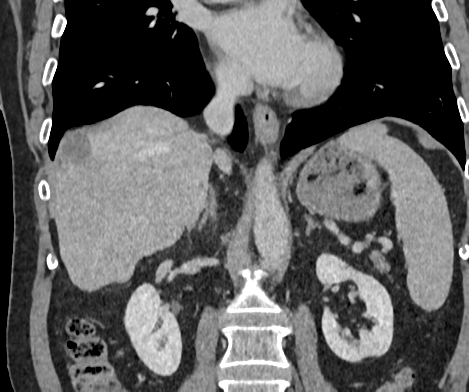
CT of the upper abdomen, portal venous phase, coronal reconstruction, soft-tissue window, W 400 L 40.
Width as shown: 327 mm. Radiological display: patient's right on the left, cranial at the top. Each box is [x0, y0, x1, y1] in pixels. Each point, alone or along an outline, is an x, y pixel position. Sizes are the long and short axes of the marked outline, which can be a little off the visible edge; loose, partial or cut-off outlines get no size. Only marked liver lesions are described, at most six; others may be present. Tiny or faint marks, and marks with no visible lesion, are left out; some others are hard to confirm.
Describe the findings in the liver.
There is a rounded poorly enhancing, hypoattenuating lesion in the right lobe, abutting the liver capsule, measuring about 24 by 22 mm.
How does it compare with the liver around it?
It is hypoattenuating to the liver parenchyma by about 45 HU (40 versus 85 HU).
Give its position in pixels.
Position: [60, 132, 90, 165].